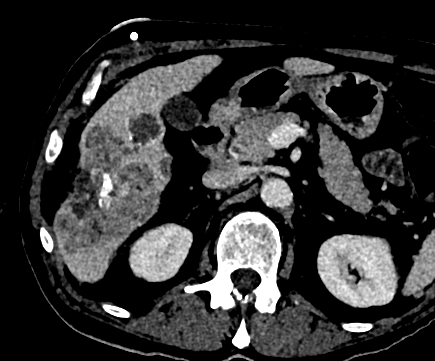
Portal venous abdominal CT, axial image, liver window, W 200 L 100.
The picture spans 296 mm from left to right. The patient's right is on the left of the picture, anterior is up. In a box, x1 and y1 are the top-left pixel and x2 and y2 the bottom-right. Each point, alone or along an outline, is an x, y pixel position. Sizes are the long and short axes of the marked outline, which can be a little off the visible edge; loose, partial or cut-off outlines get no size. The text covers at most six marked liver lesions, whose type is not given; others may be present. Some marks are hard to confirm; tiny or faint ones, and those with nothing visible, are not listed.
Findings: One marked liver lesion appears as two separate parts on this slice. (1a) Lobulated hypoattenuating part, 110 x 59 mm overall, in the right hepatic lobe, subcapsular, within x1=55 y1=114 x2=162 y2=253. (1b) Ovoid hypoattenuating part, 12 x 9 mm, in the right lobe, subcapsular, within x1=159 y1=158 x2=171 y2=174. Part 1a measures about 80 HU against about 110 HU in the liver around it. Its attenuation is heterogeneous, from about 35 to 120 HU. It could be a cluster of lesions or two adjacent lesions that have merged. It contains markedly hyperattenuating material (over 300 HU) at (107, 183).